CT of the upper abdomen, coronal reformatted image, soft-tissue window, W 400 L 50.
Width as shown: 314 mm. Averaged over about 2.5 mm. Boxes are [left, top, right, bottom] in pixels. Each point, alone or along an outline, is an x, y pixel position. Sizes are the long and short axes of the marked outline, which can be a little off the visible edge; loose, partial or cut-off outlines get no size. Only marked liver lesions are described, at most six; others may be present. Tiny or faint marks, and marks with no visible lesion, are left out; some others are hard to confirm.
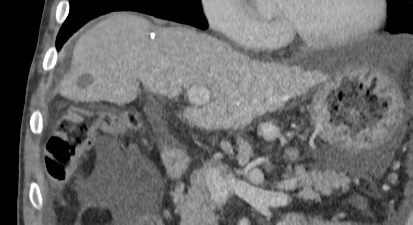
Description: This plane shows a hypoattenuating lesion in the right lobe, about 14 by 12 mm. It measures about 30 HU against about 90 HU in the liver around it. It is well circumscribed. Outline: 83,72 87,72 88,74 90,74 93,79 92,83 86,88 81,88 77,86 76,83 77,76 82,74.
Conclusion: Hypoattenuating lesion in the right lobe, up to 1.4 cm here.